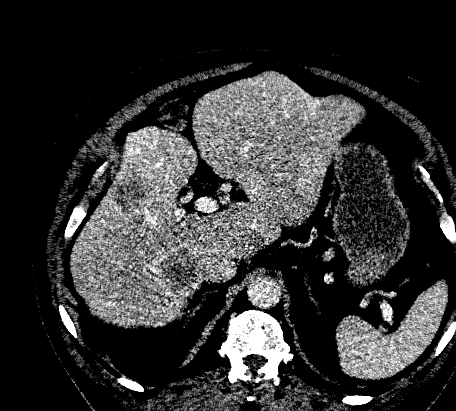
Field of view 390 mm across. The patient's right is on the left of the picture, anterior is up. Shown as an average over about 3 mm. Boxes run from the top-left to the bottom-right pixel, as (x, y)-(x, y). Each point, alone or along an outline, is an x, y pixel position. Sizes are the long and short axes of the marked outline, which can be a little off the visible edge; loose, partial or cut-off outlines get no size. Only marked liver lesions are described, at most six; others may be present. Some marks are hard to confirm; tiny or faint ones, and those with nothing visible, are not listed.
Abdominal CT with intravenous contrast, portal venous phase, axial slice, liver window.
Two focal liver lesions are marked on this slice. (1) 3.6 x 3.2 cm rounded hypoattenuating, poorly enhancing mass mostly in the right hepatic lobe, outline (180, 249) (186, 249) (188, 253) (195, 260) (197, 264) (197, 278) (196, 281) (190, 287) (173, 289) (166, 283) (163, 278) (162, 263). (2) 3.6 x 3.0 cm round hypoattenuating lesion mostly in the right hepatic lobe, outline (132, 169) (146, 180) (149, 186) (149, 191) (147, 196) (143, 200) (129, 209) (124, 210) (116, 202) (114, 198) (114, 187) (124, 177) (126, 173). Lesion 1 measures about 55 HU against about 85 HU in the liver around it.